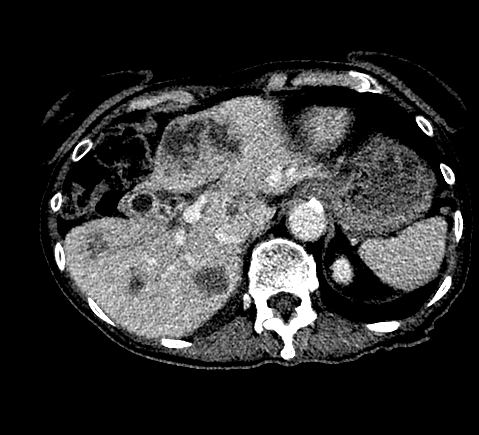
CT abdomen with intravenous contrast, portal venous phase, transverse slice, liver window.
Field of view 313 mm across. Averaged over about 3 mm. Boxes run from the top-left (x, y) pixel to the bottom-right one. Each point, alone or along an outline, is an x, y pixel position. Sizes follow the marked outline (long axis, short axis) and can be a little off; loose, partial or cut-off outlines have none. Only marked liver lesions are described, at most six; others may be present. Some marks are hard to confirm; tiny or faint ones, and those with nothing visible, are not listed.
Findings: This slice shows at least five marked liver lesions. (1) 55 by 34 mm hypoattenuating lesion in the liver, within (160, 118) to (241, 171). (2) 23 by 20 mm rounded poorly enhancing, hypoattenuating lesion mainly in the right lobe, within (194, 266) to (228, 295). (3) Hypoattenuating lesion in the right lobe, at (97, 245). It is larger on the slices below. (4) Hypoattenuating focal lesion in the liver, at (234, 208). It is larger on the slices above. (5) 13 by 10 mm hypoattenuating, poorly enhancing lesion in the right hepatic lobe, posteriorly, within (129, 274) to (144, 292). Lesion 1's attenuation is about 55 HU; the adjacent liver is about 100 HU. It is partially enhancing, ranging from about 25 to 90 HU.
IMPRESSION: Multiple liver lesions, up to 5.5 cm here. All are hypoattenuating to the liver.